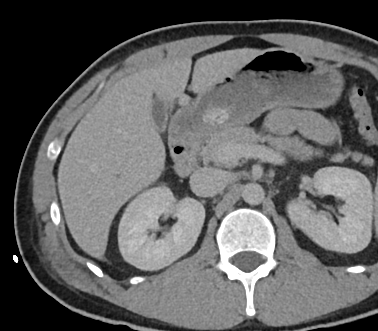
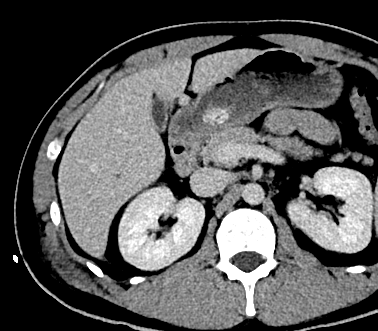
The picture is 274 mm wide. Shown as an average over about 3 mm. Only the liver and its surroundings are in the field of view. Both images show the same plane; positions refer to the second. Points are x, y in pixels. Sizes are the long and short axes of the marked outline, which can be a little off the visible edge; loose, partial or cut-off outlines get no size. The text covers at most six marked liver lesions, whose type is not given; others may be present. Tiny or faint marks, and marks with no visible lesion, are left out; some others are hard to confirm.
Liver CT, transverse slice, soft-tissue window, then liver window.
On this image: This slice shows a hypoattenuating focal lesion in the right hepatic lobe, about 4 mm. At this size it is too small to characterize. Position: (117, 175).
Summary: Hypoattenuating focal lesion in the right hepatic lobe, up to 4 mm here.